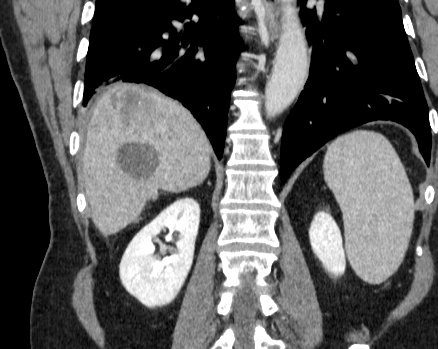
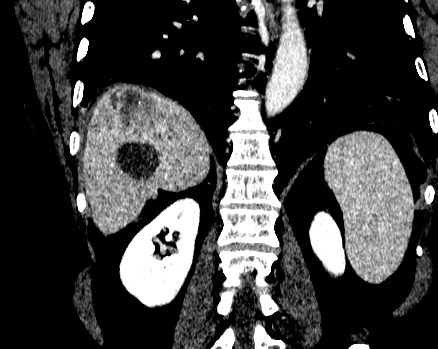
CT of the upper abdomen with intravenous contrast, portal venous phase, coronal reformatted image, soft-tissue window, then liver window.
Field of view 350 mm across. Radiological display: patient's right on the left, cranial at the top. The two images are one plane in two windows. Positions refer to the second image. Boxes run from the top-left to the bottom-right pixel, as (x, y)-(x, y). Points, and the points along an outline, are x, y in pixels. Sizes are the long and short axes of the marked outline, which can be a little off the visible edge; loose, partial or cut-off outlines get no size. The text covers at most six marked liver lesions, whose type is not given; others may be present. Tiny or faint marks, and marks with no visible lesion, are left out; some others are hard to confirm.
Two marked liver lesions are seen on this plane. (1) 3.5 x 3.1 cm hypoattenuating mass lesion in the right hepatic lobe, within (116, 143)-(158, 179). (2) Hypoattenuating lesion in the right lobe, at (134, 107). Lesion 1's attenuation is about 25 HU; the adjacent liver is about 105 HU. Its margin is well defined.